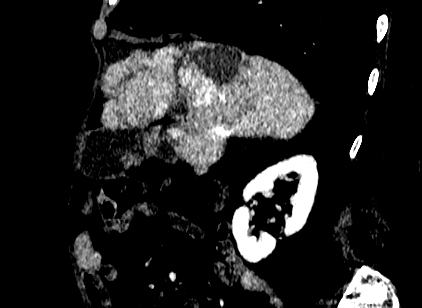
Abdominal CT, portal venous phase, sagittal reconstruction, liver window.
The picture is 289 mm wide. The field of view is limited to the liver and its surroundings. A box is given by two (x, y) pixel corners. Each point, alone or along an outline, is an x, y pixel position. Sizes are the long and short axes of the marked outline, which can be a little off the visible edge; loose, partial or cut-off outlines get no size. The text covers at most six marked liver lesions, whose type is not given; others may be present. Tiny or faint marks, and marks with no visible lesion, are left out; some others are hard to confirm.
On this image: Hypoattenuating, poorly enhancing lesion in the right lobe, subcapsular, about 3.7 x 2.9 cm. Its attenuation is about 50 HU; the adjacent liver is about 120 HU. Its outline runs through (219, 44) (231, 45) (232, 47) (237, 48) (242, 57) (238, 75) (227, 84) (221, 85) (216, 84) (201, 70) (196, 68) (189, 59) (190, 51) (193, 48) (199, 47) (200, 45).
Impression: Hypoattenuating, poorly enhancing lesion in the right lobe, 3.7 cm on this plane.